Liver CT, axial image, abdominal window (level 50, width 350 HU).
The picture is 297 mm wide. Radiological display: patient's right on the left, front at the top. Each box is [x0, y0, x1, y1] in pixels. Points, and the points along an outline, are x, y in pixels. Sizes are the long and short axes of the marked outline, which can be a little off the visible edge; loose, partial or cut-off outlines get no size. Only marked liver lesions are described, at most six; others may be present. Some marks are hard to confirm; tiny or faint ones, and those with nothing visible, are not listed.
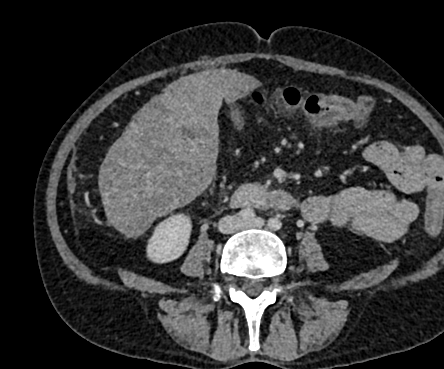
Findings: This slice shows two marked liver lesions. (1) Hypoattenuating lesion, in the liver, at (189, 132). (2) Hypoattenuating focal lesion, in the liver, at (156, 106). Lesion 1 measures about 30 HU against about 60 HU in the liver around it.
Conclusion: Multiple liver lesions.